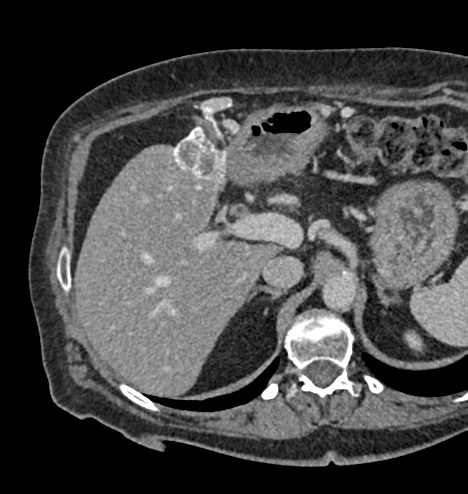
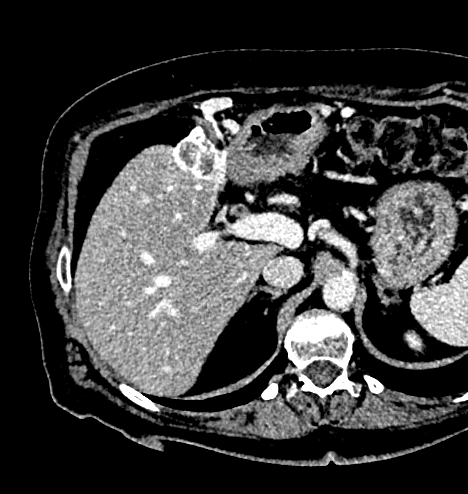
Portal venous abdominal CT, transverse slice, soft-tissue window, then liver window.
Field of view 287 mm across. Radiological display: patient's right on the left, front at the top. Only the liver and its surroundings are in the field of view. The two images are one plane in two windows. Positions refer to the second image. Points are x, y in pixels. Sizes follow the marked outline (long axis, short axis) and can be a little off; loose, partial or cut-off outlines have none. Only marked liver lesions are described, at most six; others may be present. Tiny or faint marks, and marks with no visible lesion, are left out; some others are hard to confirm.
- Findings: Oval heterogeneous lesion in the liver, subcapsular, about 3.3 x 2.3 cm.
- Appearance: It is heterogeneous, ranging from about 35 to 160 HU. It contains markedly hyperattenuating material (over 300 HU).
- Impression: Oval heterogeneous lesion in the liver, up to 3.3 cm here.